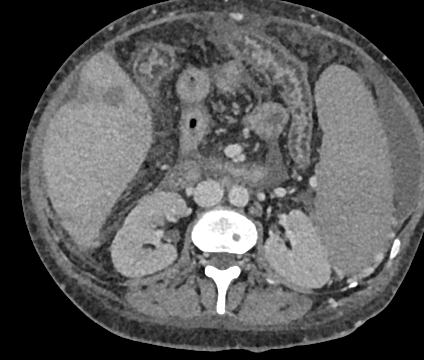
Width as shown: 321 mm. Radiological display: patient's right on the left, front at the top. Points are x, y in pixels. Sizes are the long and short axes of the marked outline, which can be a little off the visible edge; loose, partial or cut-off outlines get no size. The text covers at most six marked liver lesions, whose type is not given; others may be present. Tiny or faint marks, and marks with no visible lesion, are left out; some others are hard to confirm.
CT of the liver, portal venous phase, axial slice, abdominal window (level 50, width 400 HU).
{"findings": "Two focal liver lesions are marked on this slice. (1) Lobulated hypoattenuating, poorly enhancing lesion, mostly in the right hepatic lobe, at (115, 96). (2) Hypoattenuating lesion, in the right hepatic lobe, at (65, 218).", "appearance": "Lesion 1's attenuation is about 55 HU; the adjacent liver is about 95 HU. It could be a cluster of lesions or two adjacent lesions that have merged.", "impression": "Two liver lesions in the right lobe on this slice."}